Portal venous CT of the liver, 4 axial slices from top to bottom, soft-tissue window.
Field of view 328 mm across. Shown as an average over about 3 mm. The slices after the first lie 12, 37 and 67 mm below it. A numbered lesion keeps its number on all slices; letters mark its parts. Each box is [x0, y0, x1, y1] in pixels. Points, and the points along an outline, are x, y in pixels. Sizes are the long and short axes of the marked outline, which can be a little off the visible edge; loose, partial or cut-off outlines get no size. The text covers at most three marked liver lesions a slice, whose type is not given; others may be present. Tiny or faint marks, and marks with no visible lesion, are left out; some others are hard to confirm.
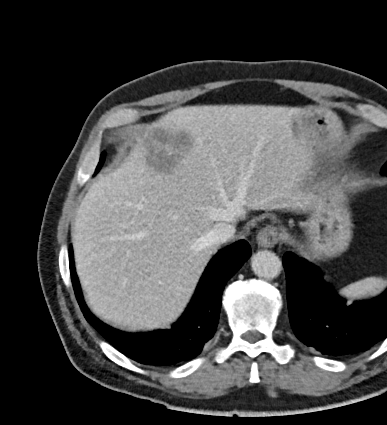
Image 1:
(1) This slice shows a round poorly enhancing, hypoattenuating mass in the liver, about 45 x 40 mm. It measures about 55 HU against about 110 HU in the liver around it. Its bounding box is [143, 127, 192, 173].
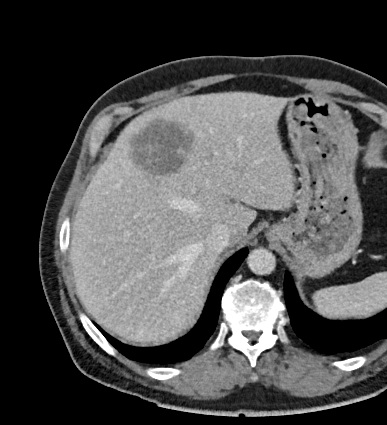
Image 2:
(1) This slice shows a round hypoattenuating, poorly enhancing mass lesion in the liver, about 57 x 49 mm. It is hypoattenuating to the liver parenchyma by about 65 HU (45 versus 110 HU). It lies within [130, 119, 194, 175].
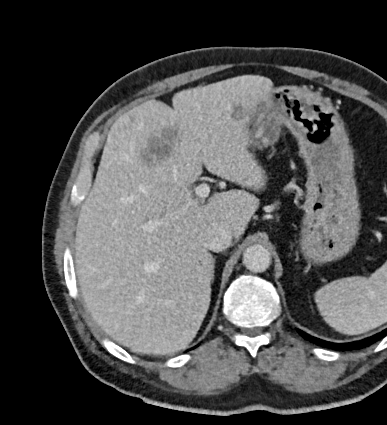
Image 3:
Two marked liver lesions are seen on this slice. (1) 42 x 24 mm hypoattenuating, poorly enhancing lesion in the liver, within [140, 127, 178, 166]. (2) Poorly enhancing, hypoattenuating focal lesion, 16 x 14 mm, in the left hepatic lobe, within [231, 104, 249, 119]. Lesion 1's attenuation is about 55 HU; the adjacent liver is about 105 HU.
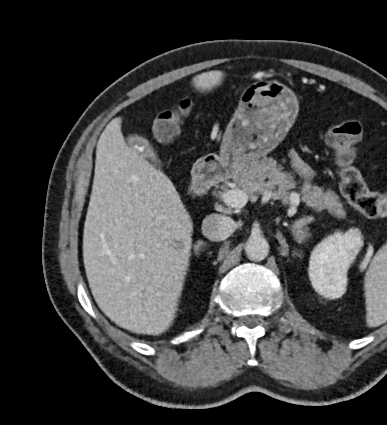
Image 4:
(3) An ovoid hypoattenuating focal lesion is seen in the right lobe; it measures about 12 x 9 mm on this slice. Its attenuation is about 65 HU; the adjacent liver is about 105 HU. Location on the image: [171, 240, 184, 249].
Impression: The scan holds three marked liver lesions in both lobes. The largest has a longest axial diameter of 57 mm over all slices, spans 49 mm from top to bottom and holds about 66 mL.